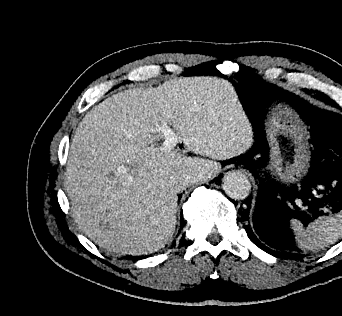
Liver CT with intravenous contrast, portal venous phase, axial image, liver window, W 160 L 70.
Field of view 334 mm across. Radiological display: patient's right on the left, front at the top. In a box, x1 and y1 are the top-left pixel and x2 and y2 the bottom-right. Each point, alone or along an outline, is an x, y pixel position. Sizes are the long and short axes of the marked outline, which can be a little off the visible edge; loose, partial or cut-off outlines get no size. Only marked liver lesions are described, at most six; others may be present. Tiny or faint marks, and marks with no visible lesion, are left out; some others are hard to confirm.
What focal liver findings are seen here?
Hypoattenuating focal lesion in the right hepatic lobe, about 0.7 cm. At this size it is too small to characterize.
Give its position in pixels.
It lies within x1=108 y1=172 x2=113 y2=177.